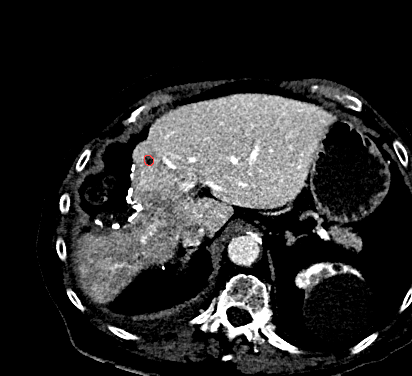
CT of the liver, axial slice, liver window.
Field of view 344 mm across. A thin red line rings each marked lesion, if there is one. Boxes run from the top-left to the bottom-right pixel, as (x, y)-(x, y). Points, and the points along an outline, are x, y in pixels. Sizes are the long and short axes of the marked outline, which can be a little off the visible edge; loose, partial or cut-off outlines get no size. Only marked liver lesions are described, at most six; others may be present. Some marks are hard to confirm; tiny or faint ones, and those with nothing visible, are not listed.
{"findings": "There is a hypoattenuating lesion in the liver, measuring about 0.8 cm. At this size it is too small to characterize.", "impression": "Hypoattenuating lesion in the liver, up to 8 mm here."}